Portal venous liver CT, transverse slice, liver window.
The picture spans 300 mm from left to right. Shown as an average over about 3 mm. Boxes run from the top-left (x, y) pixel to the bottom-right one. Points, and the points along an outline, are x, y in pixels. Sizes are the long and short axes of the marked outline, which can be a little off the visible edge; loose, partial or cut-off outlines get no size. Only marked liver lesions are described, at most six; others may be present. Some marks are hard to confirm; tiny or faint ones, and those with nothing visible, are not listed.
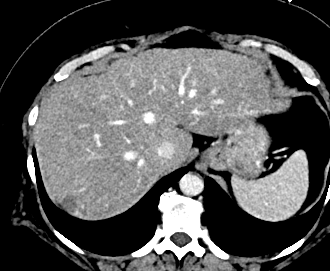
FINDINGS: There is a hypoattenuating lesion in the right liver lobe, posteriorly. Position: (70, 201).
Conclusion: Hypoattenuating lesion in the right liver lobe.